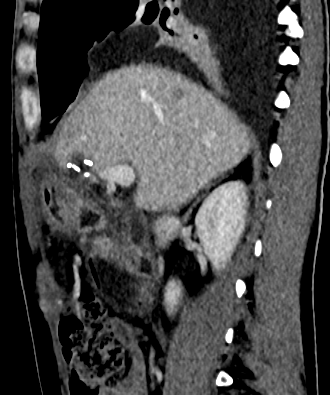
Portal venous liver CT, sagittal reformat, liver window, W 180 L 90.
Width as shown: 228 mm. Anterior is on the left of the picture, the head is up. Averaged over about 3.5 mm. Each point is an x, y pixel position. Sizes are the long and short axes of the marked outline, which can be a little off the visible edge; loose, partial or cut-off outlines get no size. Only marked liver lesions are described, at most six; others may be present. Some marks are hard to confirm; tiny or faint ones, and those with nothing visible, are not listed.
FINDINGS: There is a hypoattenuating focal lesion in the liver, measuring about 0.9 x 0.7 cm. It lies at (177, 92).
Conclusion: Hypoattenuating focal lesion in the liver, 9 mm on this plane.